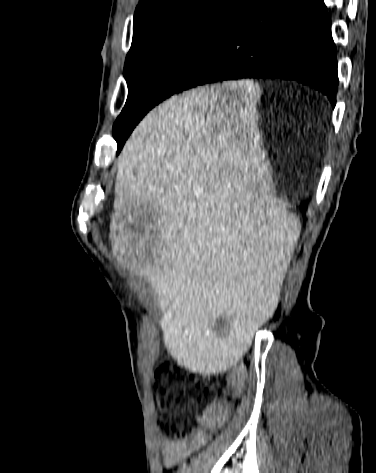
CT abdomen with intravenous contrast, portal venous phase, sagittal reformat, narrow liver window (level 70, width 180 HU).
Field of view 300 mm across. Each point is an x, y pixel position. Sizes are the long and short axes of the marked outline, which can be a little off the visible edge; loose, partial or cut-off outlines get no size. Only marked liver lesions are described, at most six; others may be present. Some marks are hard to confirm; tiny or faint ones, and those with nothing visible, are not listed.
At least two marked liver lesions are seen on this plane. (1) Hypoattenuating mass lesion, in the right hepatic lobe, anteriorly, at (137, 232). This plane passes near its edge. (2) 20 by 15 mm oval hypoattenuating lesion in the right liver lobe, at (221, 327). Lesion 1 is hypoattenuating to the liver parenchyma by about 20 HU (75 versus 95 HU).